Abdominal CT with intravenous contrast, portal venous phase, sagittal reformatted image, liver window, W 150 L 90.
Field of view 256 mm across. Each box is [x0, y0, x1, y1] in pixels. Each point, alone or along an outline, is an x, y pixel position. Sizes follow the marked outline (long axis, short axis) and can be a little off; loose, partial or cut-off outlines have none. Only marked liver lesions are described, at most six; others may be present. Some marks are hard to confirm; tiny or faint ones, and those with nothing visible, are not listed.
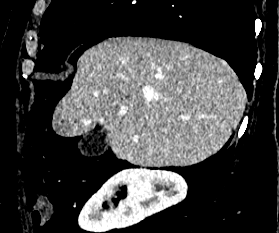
Findings: A hypoattenuating lesion is seen in the right liver lobe, toward the front, subcapsular; it measures about 16 x 14 mm on this plane. It is hypoattenuating to the liver parenchyma by about 20 HU (85 versus 105 HU). Its edge follows 56,118 63,119 69,124 69,129 66,132 60,133 55,130 54,122.
IMPRESSION: Hypoattenuating lesion in the right liver lobe, up to 1.6 cm here.